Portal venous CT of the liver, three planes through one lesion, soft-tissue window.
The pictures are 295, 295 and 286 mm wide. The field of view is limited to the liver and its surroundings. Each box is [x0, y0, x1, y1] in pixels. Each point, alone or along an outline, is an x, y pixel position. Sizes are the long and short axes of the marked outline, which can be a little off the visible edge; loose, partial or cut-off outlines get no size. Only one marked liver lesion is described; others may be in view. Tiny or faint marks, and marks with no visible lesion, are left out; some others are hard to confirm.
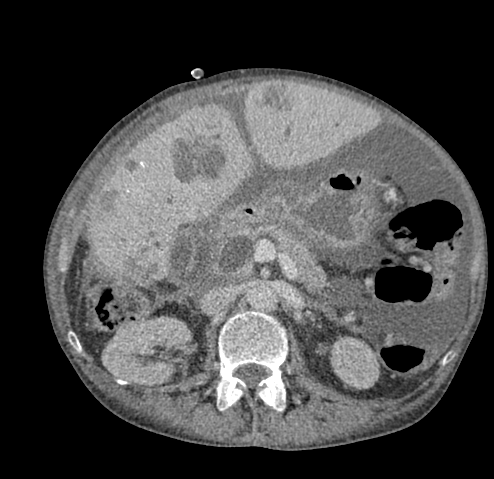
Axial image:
This slice shows a hypoattenuating focal lesion in the right liver lobe. It measures about 65 HU against about 95 HU in the liver around it. Position: (140, 267).
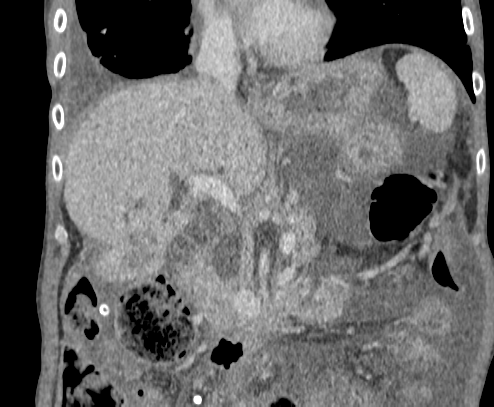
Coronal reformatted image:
Position: (141, 246).
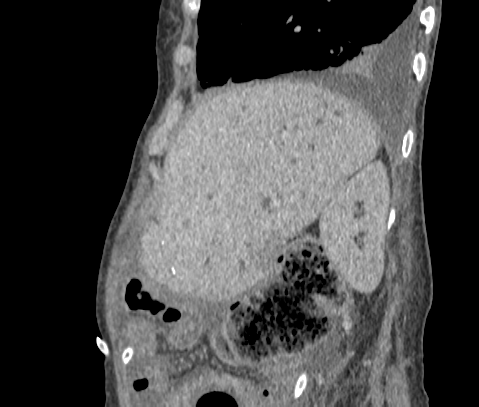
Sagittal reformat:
It lies at (262, 254).
Impression: Hypoattenuating focal lesion in the right liver lobe.